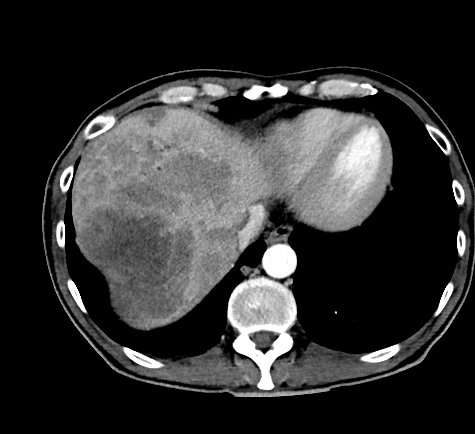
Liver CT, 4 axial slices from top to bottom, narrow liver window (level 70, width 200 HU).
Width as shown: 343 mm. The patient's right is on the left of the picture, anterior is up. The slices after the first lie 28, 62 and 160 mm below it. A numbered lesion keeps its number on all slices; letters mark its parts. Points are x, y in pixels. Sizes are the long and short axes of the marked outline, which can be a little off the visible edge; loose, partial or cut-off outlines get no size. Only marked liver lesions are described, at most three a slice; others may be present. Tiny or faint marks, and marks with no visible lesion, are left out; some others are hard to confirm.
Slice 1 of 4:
There are at least three marked areas on this slice; they are parts of at least two liver lesions. (1a) Large hypoattenuating part mainly in the right lobe, at (133, 241). (1b) Hypoattenuating part, in the liver, at (221, 234). (2) 15 by 12 mm hypoattenuating lesion in the liver, at (154, 116). Part 1a measures about 55 HU against about 85 HU in the liver around it. Its outline is notched, as when neighboring lesions touch.
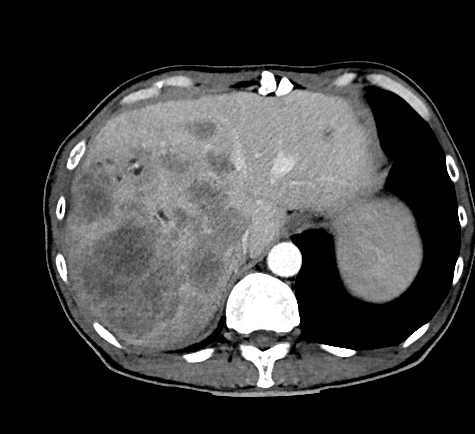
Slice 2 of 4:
There are four marked areas on this slice; they are parts of three liver lesions. (1a) Large hypoattenuating part mostly in the right hepatic lobe, at (131, 273). (1b) Ovoid hypoattenuating part, 42 by 27 mm, in the right lobe, at (94, 186). (3) 20 by 14 mm hypoattenuating lesion mostly in the left hepatic lobe, at (204, 130). Part 1a measures about 60 HU against about 85 HU in the liver around it. It could be a cluster of lesions or two adjacent lesions that have merged.
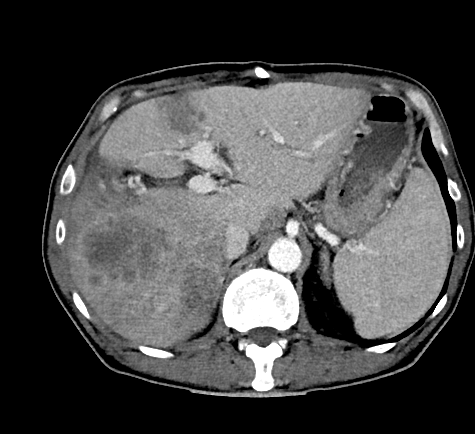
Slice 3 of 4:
This slice shows at least three marked areas, which belong to at least two liver lesions. (1a) Hypoattenuating part, 71 by 50 mm, in the right lobe, at (126, 247). (1b) Faintly hypoattenuating part, 46 by 31 mm, mainly in the right lobe, at (201, 287). (4) Hypoattenuating lesion in the liver, at (180, 109). Part 1a's attenuation is about 55 HU; the adjacent liver is about 75 HU.
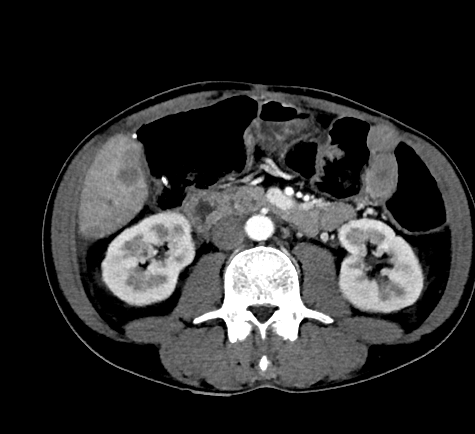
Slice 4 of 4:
(5) A hypoattenuating focal lesion is seen in the right hepatic lobe; it measures about 17 by 14 mm on this slice. Its attenuation is about 55 HU; the adjacent liver is about 80 HU.
Summary: Six marked liver lesions are seen on these slices in both lobes.